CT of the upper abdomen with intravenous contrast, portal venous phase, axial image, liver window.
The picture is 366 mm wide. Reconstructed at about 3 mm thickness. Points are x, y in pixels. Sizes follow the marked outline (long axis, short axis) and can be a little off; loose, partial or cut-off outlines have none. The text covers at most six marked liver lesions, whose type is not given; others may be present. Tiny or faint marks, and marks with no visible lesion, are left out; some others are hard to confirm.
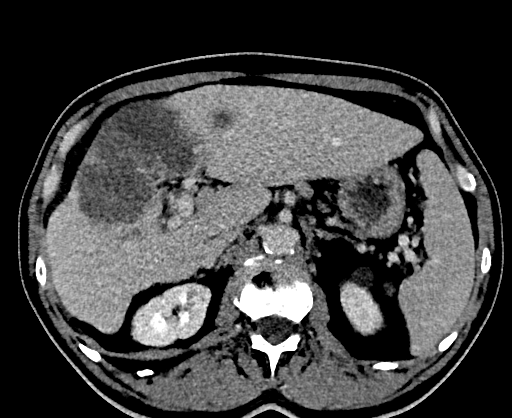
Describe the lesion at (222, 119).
Rounded hypoattenuating, poorly enhancing lesion in the left hepatic lobe, about 1.5 x 1.5 cm. It is hypoattenuating to the liver parenchyma by about 45 HU (50 versus 95 HU).
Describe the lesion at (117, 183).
Poorly enhancing, hypoattenuating mass mostly in the right hepatic lobe, subcapsular, about 9.9 x 6.5 cm. Its attenuation is about 45 HU; the adjacent liver is about 90 HU.